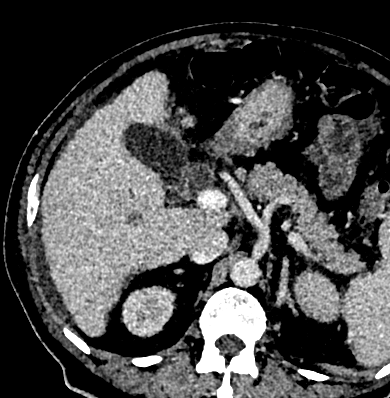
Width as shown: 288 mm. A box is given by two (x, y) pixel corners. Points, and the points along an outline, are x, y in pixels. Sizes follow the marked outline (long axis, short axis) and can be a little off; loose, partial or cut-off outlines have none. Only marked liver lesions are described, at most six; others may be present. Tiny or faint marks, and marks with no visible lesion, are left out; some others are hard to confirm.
CT of the upper abdomen, axial slice, liver window, W 160 L 60.
{"findings": "Hypoattenuating focal lesion in the right lobe. This slice passes near its upper end.", "appearance": "It is hypoattenuating to the liver parenchyma by about 40 HU (45 versus 85 HU).", "position": "(134, 216).", "impression": "Hypoattenuating focal lesion in the right lobe."}